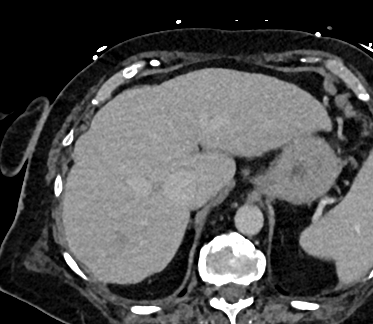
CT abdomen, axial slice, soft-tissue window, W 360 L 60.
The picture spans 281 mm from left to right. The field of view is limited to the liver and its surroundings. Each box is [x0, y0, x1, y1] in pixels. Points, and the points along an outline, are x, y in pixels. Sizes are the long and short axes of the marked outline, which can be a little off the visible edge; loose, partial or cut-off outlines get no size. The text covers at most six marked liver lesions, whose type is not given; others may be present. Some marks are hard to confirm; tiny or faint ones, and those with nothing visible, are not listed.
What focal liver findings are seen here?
Round hypoattenuating focal lesion in the right hepatic lobe, posteriorly. It is larger on the slices below.
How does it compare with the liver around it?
It measures about 65 HU against about 90 HU in the liver around it.
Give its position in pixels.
It lies at (121, 240).